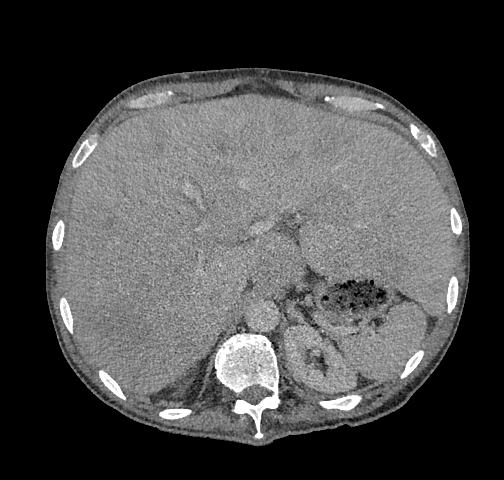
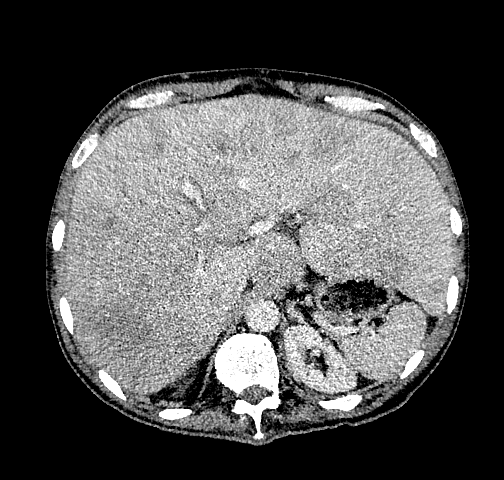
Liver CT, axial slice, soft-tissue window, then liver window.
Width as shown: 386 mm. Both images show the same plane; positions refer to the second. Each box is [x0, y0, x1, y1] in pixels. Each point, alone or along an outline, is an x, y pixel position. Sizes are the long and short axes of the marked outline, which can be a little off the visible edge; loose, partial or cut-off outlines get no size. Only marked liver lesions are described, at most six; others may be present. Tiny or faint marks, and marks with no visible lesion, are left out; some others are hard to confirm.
On this image: This slice shows at least nine marked areas, which belong to at least eight liver lesions. (1) Slightly hypoattenuating lesion, in the left liver lobe, at (329, 204). (2) Lesion, in the right liver lobe, posteriorly, at (113, 323). (3a) Slightly hypoattenuating part in the left liver lobe, at (327, 139). (4) Mildly hypoattenuating lesion, in the left hepatic lobe, at (282, 117). (5) Lobulated mildly hypoattenuating lesion in the liver, at (156, 127). (6) Hypoattenuating lesion, 18 by 15 mm, in the left hepatic lobe, within [211, 133, 230, 154]. Lesion 1 measures about 65 HU against about 80 HU in the liver around it.
IMPRESSION: Multiple liver lesions in both lobes.